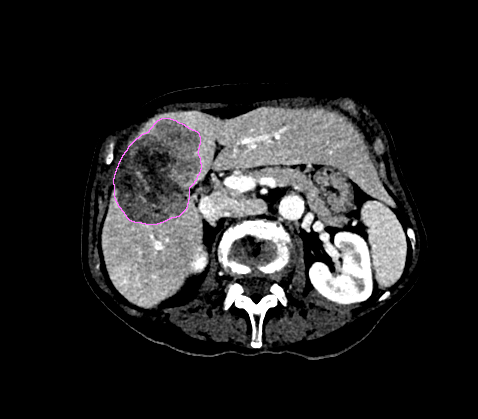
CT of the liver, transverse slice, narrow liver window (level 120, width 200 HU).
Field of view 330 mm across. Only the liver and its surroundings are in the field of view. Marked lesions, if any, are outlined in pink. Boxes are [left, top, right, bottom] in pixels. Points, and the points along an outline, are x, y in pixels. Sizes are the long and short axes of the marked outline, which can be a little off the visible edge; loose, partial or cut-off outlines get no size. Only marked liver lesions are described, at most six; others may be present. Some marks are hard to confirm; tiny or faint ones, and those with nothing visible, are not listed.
Oval hypoattenuating lesion mostly in the right hepatic lobe, about 76 by 56 mm. Its attenuation is about 85 HU; the adjacent liver is about 145 HU. It is heterogeneous, ranging from about 35 to 120 HU. It is well defined.